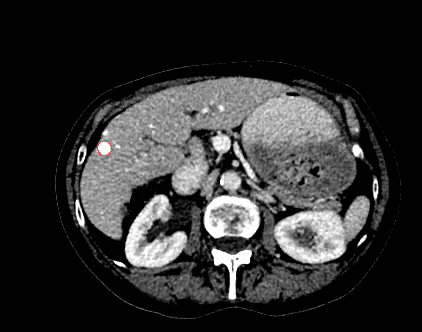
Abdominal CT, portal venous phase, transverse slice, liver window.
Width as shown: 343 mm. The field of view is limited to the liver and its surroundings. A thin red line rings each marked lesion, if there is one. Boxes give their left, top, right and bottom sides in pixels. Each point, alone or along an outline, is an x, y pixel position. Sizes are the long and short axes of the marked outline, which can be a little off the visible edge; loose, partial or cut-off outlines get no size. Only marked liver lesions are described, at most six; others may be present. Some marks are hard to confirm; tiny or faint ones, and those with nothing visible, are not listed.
Findings: This slice shows a rounded markedly hyperattenuating lesion in the right liver lobe, about 11 x 10 mm. It contains markedly hyperattenuating material (over 500 HU) at (103, 147).
Impression: Rounded markedly hyperattenuating lesion in the right liver lobe, 1.1 cm on this slice.